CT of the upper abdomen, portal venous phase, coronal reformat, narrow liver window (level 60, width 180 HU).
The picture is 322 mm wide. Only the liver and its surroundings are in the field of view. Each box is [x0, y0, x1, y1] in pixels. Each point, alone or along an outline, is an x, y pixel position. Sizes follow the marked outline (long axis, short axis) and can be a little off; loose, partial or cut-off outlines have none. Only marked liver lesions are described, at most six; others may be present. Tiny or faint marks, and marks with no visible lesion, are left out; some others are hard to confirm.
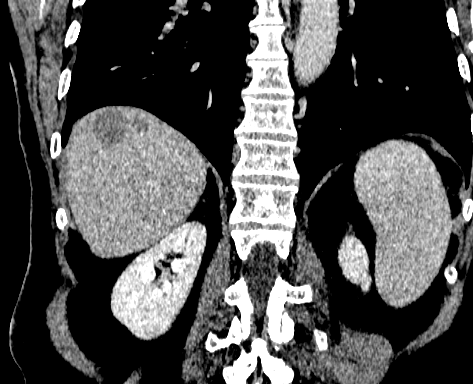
On this image: There is a hypoattenuating mass lesion in the right liver lobe, measuring about 38 by 25 mm. It is hypoattenuating to the liver parenchyma by about 30 HU (55 versus 85 HU). Position: [92, 109, 147, 146].
Summary: Hypoattenuating mass lesion, 3.8 cm, in the right liver lobe.